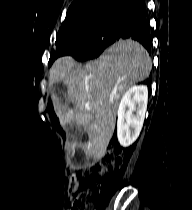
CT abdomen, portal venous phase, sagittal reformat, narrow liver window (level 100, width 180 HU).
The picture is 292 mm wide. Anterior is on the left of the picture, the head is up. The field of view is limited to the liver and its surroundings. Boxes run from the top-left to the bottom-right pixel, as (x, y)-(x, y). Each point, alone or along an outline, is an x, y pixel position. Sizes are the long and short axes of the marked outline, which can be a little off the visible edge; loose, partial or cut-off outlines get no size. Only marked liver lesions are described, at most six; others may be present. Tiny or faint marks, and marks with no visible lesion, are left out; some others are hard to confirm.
Findings: This plane shows three marked areas that join into one lesion outside it. (1a) Lobulated hypoattenuating part, mostly in the right hepatic lobe, at (59, 89). (1b) 43 by 33 mm hypoattenuating part in the right lobe, outline (71, 121) (75, 121) (78, 123) (79, 125) (81, 125) (83, 127) (83, 129) (86, 131) (88, 134) (88, 139) (86, 142) (78, 143) (77, 142) (68, 142) (67, 141) (66, 131) (64, 128) (64, 126) (66, 123) (68, 123). (1c) Lobulated hypoattenuating, poorly enhancing part, in the right hepatic lobe, at (77, 156). Part 1a measures about 70 HU against about 105 HU in the liver around it. It may consist of adjoining lesions.